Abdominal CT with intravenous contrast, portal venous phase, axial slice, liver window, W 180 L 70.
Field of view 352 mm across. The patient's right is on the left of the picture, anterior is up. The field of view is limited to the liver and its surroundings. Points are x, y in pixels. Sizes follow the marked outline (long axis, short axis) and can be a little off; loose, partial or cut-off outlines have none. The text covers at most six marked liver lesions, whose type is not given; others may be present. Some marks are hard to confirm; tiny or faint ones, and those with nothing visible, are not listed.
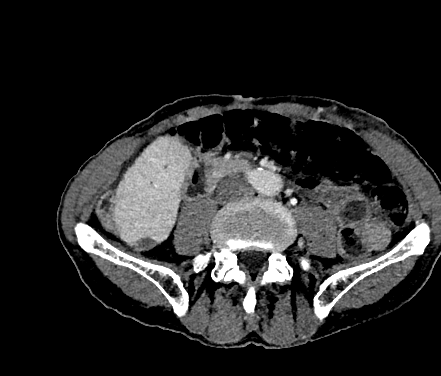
- Findings: A hypoattenuating lesion is seen in the right hepatic lobe, toward the back, subcapsular; it measures about 1.3 x 1.0 cm on this slice.
- Appearance: It measures about 40 HU against about 100 HU in the liver around it. Its margin is well defined.
- Position: (147, 243).
- Impression: Hypoattenuating lesion in the right hepatic lobe, 1.3 cm on this slice.